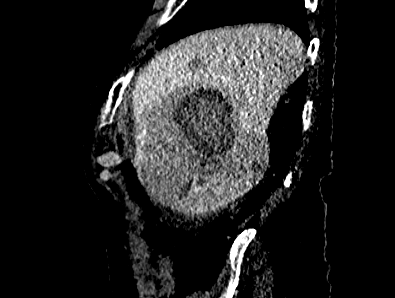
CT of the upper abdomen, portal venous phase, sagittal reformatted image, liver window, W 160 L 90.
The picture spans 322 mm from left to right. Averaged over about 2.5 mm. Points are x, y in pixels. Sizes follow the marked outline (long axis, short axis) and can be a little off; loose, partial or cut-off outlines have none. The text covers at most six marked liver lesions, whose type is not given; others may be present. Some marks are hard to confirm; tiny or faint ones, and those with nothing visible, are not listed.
FINDINGS: This plane shows two marked liver lesions. (1) Large hypoattenuating mass lesion in the right liver lobe, at (191, 157). (2) Hypoattenuating focal lesion in the right liver lobe, at (197, 63). Only its margin lies in this plane. Lesion 1 measures about 75 HU against about 105 HU in the liver around it. It is partially enhancing, ranging from about 30 to 105 HU.
IMPRESSION: Multiple liver lesions in the right lobe.